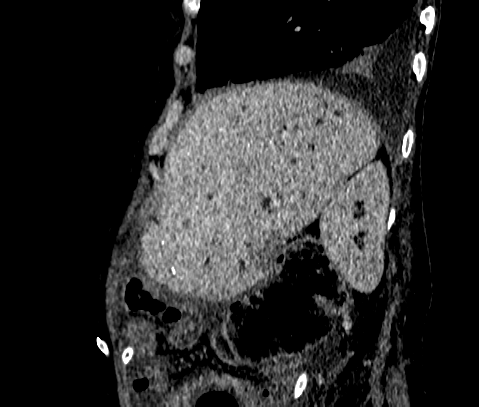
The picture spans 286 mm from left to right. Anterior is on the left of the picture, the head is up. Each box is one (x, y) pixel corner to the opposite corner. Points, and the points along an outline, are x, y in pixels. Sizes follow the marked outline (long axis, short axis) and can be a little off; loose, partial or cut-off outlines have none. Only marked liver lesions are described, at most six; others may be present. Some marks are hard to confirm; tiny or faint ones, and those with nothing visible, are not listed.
Portal venous abdominal CT, sagittal reformatted image, liver window.
Hypoattenuating focal lesion in the right hepatic lobe. It measures about 70 HU against about 95 HU in the liver around it. Position: (262, 254).